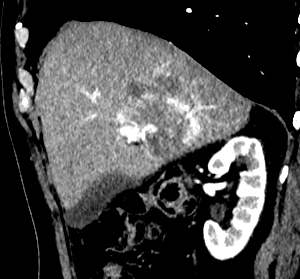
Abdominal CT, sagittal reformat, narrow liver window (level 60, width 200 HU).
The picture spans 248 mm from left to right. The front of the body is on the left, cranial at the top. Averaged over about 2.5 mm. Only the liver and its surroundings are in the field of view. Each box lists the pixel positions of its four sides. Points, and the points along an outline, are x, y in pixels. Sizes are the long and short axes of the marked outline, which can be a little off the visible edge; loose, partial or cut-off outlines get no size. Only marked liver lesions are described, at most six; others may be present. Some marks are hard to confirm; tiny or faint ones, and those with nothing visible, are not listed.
Large hypoattenuating lesion mostly in the right hepatic lobe. It is hypoattenuating to the liver parenchyma by about 20 HU (60 versus 80 HU). Its attenuation is heterogeneous, from about 35 to 95 HU. Its outline is notched, as when neighboring lesions touch. It lies at (167, 129).